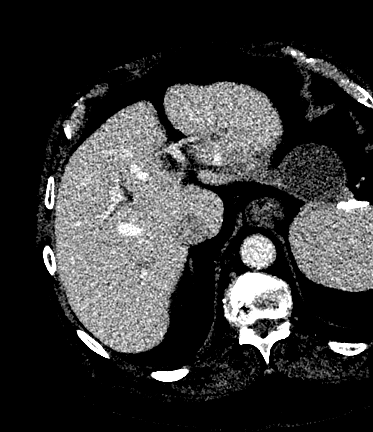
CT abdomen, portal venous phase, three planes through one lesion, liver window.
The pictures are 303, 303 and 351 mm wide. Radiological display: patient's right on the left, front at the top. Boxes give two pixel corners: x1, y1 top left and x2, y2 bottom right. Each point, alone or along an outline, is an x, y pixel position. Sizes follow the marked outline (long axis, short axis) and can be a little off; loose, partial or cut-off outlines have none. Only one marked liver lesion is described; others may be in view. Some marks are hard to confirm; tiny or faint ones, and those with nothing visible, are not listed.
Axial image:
This slice shows a poorly enhancing, hypoattenuating lesion in the left lobe, about 57 x 47 mm. Its attenuation is about 50 HU; the adjacent liver is about 120 HU. It lies within x1=279 y1=144 x2=345 y2=203.
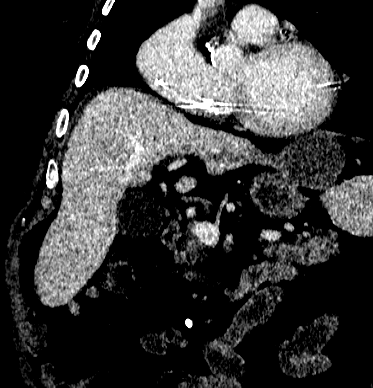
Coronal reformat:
56 x 43 mm. Location on the image: x1=276 y1=135 x2=344 y2=186.
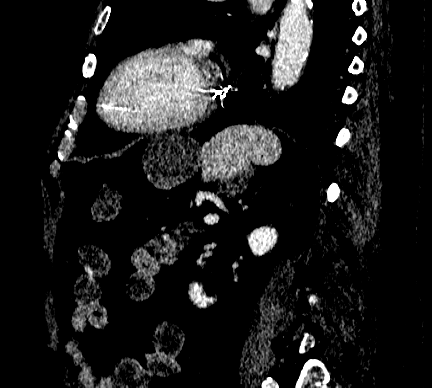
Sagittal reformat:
50 x 43 mm. Position: x1=142 y1=135 x2=202 y2=189.
Summary: Poorly enhancing, hypoattenuating lesion in the left lobe.